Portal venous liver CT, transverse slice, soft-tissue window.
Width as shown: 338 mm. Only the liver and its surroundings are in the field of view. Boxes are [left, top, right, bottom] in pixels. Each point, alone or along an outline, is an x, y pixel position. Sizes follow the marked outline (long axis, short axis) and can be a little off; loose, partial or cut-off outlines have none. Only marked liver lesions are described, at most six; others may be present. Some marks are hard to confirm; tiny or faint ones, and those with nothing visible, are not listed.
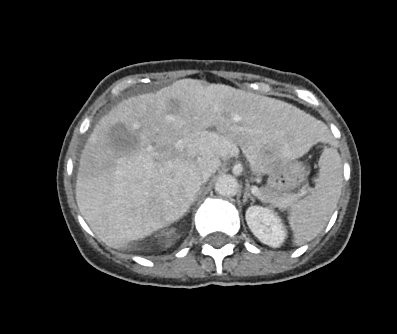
- Findings: At least three marked liver lesions are seen on this slice. (1) Rounded poorly enhancing, hypoattenuating lesion, 30 x 28 mm, in the right lobe, outline 116,123 123,123 134,131 138,136 139,139 138,148 129,155 114,156 106,146 108,130 112,125. (2) Hypoattenuating focal lesion in the liver, at (269, 158). (3) Rounded hypoattenuating lesion, 15 x 14 mm, in the liver, outline 172,98 177,99 181,104 181,110 176,114 171,114 167,112 166,107 167,102.
- Appearance: Lesion 1 is hypoattenuating to the liver parenchyma by about 45 HU (55 versus 100 HU).
- Impression: Multiple liver lesions. All are hypoattenuating to the liver.